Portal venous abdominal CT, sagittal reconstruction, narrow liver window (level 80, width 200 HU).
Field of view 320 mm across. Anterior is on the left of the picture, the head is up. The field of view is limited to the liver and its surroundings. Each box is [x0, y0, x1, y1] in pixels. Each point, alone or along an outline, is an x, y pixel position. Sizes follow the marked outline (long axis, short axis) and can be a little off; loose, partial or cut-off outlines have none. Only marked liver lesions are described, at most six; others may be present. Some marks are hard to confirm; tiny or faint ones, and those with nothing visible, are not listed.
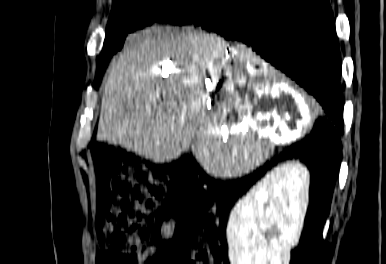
Findings: This plane shows a large heterogeneous mass lesion in the right lobe, subcapsular. It contains markedly hyperattenuating material (over 1000 HU) at (243, 127). Position: (274, 110).
Impression: Large heterogeneous mass lesion in the right lobe on this plane.